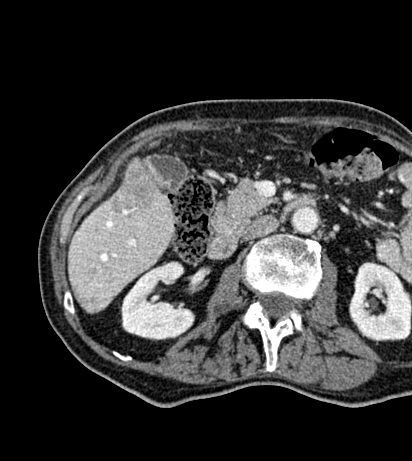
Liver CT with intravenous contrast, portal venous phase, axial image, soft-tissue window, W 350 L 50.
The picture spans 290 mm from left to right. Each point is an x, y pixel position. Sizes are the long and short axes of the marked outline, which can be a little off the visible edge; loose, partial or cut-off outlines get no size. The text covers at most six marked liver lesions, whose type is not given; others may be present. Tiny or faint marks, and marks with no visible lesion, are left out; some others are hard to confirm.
- Findings: At least two marked liver lesions are seen on this slice. (1) Hypoattenuating lesion, in the right liver lobe, at (140, 195). It is larger on the slices above. (2) Hypoattenuating lesion in the right liver lobe, posteriorly, at (94, 302). This slice passes near its lower end.
- Appearance: Lesion 1's attenuation is about 85 HU; the adjacent liver is about 115 HU.
- Impression: Multiple liver lesions in the right lobe.